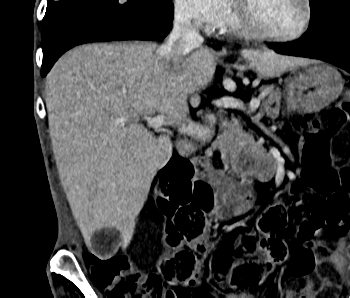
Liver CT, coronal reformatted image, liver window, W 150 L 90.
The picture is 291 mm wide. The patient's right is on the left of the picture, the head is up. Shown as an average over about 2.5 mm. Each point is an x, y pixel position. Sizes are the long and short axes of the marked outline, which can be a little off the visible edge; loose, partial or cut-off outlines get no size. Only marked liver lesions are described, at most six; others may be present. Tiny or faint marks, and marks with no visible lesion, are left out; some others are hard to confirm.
Rounded hypoattenuating lesion in the right lobe, subcapsular, about 27 by 23 mm. It is hypoattenuating to the liver parenchyma by about 50 HU (50 versus 100 HU).